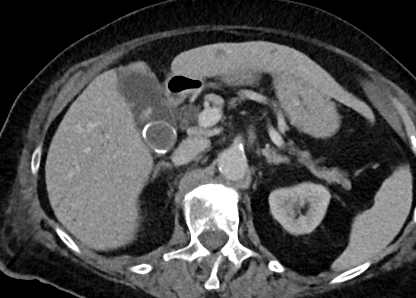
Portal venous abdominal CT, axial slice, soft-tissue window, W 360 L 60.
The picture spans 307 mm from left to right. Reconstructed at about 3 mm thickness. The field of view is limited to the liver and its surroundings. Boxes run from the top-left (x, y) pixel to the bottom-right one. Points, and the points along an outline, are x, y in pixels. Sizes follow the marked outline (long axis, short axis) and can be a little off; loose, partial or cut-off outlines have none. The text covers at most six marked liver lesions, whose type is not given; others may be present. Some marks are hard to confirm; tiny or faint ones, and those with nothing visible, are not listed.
FINDINGS: Two focal liver lesions are marked on this slice. (1) Hypoattenuating focal lesion, in the left liver lobe, at (219, 52). (2) Hypoattenuating lesion, 0.4 cm, in the left liver lobe, within (271, 49) to (275, 53). At this size, lesion 2 is too small to characterize.
IMPRESSION: Multiple liver lesions in the left lobe.